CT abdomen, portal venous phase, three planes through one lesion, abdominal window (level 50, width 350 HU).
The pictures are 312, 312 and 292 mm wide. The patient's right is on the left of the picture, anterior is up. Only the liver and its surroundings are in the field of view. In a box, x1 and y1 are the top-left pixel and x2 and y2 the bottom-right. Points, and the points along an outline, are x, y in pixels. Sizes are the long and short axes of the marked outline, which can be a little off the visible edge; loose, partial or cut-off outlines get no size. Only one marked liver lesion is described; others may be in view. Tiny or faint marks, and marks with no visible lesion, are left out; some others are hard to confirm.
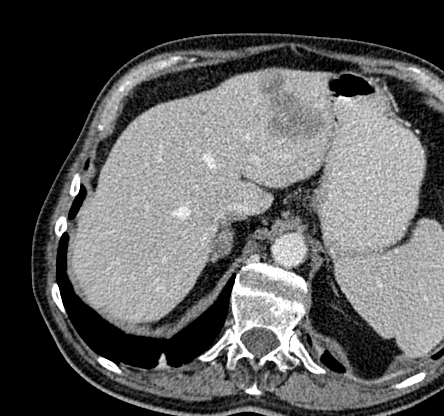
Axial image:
This slice shows a hypoattenuating mass lesion in the left liver lobe, about 58 x 34 mm overall. It is hypoattenuating to the liver parenchyma by about 45 HU (70 versus 115 HU). Its outline is notched, as when neighboring lesions touch. Outline: 267,71 276,71 281,73 284,77 283,88 285,91 299,96 323,114 324,126 321,131 314,137 309,139 292,139 275,136 268,131 267,124 270,96 262,92 259,87 260,77.
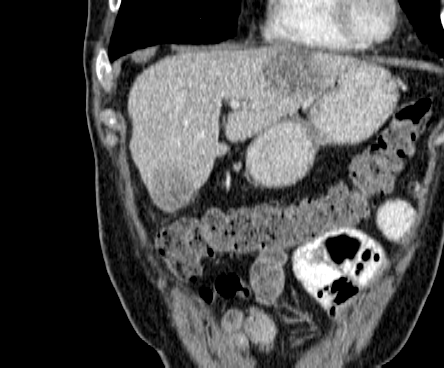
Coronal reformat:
46 x 40 mm. Its outline runs through 287,44 304,44 308,46 321,68 324,75 324,86 314,96 310,96 309,98 288,98 274,91 266,81 262,72 264,60 271,53 278,51 279,48.
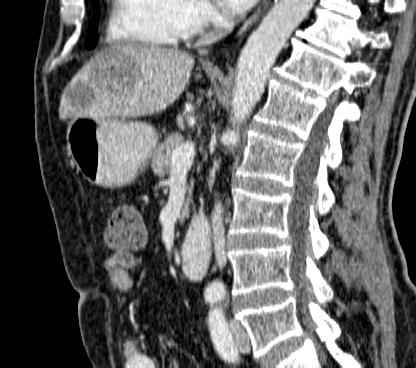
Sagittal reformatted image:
57 x 36 mm overall. Outline: 112,46 124,48 125,51 131,53 136,58 141,70 141,76 137,84 125,96 115,96 114,93 101,91 88,108 76,108 75,105 71,105 67,101 66,96 69,87 74,82 88,80 90,65 96,53.
IMPRESSION: The lesion spans 50 mm transverse, 54 mm anteroposterior and 48 mm craniocaudal, volume about 39 mL.